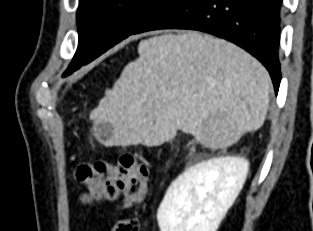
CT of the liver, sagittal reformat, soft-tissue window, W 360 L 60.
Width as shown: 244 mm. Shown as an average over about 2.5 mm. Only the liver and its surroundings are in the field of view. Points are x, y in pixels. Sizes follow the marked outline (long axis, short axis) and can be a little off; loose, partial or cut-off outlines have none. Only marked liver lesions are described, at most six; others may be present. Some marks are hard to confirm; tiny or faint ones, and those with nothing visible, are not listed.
FINDINGS: This plane shows two marked liver lesions. (1) 29 x 28 mm rounded hypoattenuating lesion in the right hepatic lobe, toward the back, at (217, 129). (2) 16 x 15 mm rounded hypoattenuating focal lesion in the right hepatic lobe, anteriorly, at (105, 130). Lesion 1's attenuation is about 95 HU; the adjacent liver is about 120 HU.
Impression: Two liver lesions in the right lobe, the largest 2.9 cm on this plane.